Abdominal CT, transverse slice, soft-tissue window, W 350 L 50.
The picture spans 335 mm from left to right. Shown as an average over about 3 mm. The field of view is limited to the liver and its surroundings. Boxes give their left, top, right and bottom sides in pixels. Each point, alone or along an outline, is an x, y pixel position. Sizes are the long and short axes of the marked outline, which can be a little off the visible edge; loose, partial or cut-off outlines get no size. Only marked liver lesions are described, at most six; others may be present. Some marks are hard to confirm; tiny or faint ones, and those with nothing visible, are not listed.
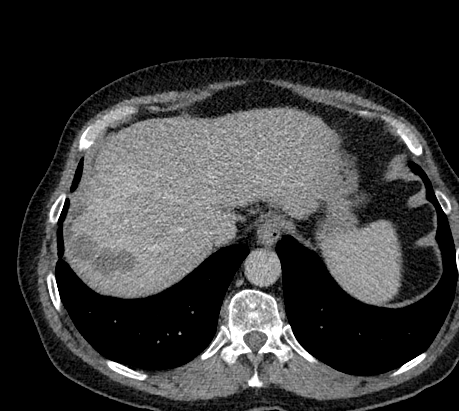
Findings: Lobulated hypoattenuating lesion in the right lobe, about 52 by 19 mm overall. Its attenuation is about 40 HU; the adjacent liver is about 80 HU. It could be a cluster of lesions or two adjacent lesions that have merged. Outline: (79, 235) (89, 236) (100, 249) (107, 249) (112, 251) (124, 250) (130, 253) (135, 259) (133, 268) (124, 272) (116, 271) (104, 275) (95, 270) (88, 261) (74, 258) (68, 251) (68, 242) (70, 239).
Impression: Lobulated hypoattenuating lesion in the right lobe, 5.2 cm on this slice.